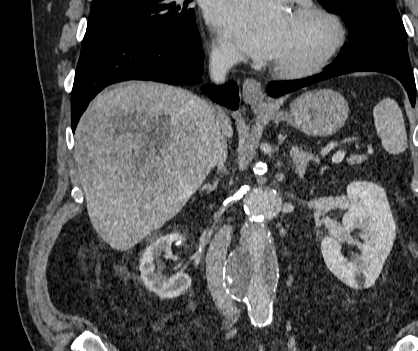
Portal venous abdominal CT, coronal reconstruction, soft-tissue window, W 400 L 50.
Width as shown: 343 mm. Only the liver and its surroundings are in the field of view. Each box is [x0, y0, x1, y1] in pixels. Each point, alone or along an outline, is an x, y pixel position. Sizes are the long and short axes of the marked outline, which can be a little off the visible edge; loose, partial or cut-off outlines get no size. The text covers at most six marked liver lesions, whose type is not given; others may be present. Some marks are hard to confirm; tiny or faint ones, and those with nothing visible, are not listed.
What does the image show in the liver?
This plane shows a large hypoattenuating mass in the right hepatic lobe.
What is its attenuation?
It is hypoattenuating to the liver parenchyma by about 20 HU (65 versus 85 HU). It is partially enhancing, ranging from about 20 to 95 HU.
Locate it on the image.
It lies at (138, 143).